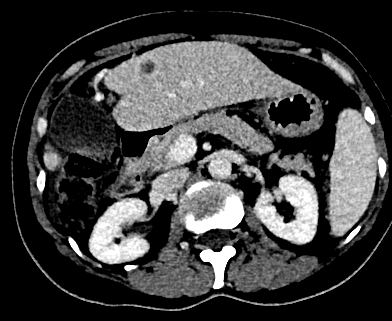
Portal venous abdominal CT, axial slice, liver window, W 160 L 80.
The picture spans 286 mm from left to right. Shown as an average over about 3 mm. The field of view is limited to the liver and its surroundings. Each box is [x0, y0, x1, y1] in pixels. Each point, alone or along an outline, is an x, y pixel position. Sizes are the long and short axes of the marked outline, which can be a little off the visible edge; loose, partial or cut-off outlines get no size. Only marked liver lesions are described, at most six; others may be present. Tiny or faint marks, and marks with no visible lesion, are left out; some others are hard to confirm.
{"findings": "This slice shows a poorly enhancing, hypoattenuating lesion in the liver, about 1.1 x 0.9 cm.", "appearance": "Its attenuation is about 45 HU; the adjacent liver is about 100 HU. Its margin is well defined.", "position": "Its outline runs through 146,61 150,61 153,64 153,69 149,73 144,73 140,69 141,64.", "impression": "Poorly enhancing, hypoattenuating lesion in the liver, up to 1.1 cm here."}